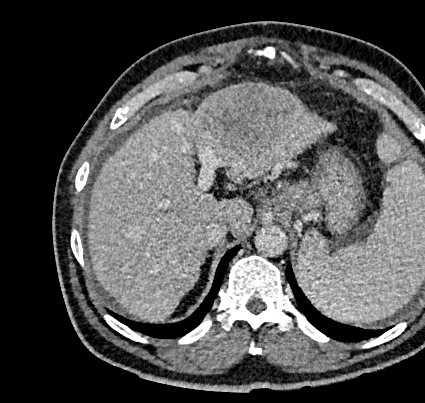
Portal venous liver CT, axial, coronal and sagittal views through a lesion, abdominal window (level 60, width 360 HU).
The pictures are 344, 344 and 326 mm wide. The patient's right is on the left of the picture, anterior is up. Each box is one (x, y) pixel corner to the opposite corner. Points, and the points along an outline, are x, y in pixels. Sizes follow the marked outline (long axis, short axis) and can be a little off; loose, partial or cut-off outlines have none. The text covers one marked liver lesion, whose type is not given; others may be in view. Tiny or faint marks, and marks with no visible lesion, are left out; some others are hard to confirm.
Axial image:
There is an oval hypoattenuating lesion in the left lobe, abutting the liver capsule, measuring about 7.7 x 5.8 cm. It is hypoattenuating to the liver parenchyma by about 25 HU (75 versus 100 HU). Its bounding box is (202, 82) to (295, 154).
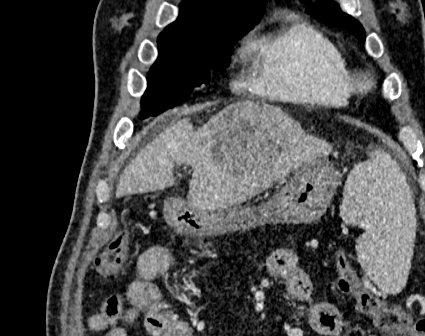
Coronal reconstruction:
7.5 x 6.3 cm. Its bounding box is (200, 104) to (292, 180).
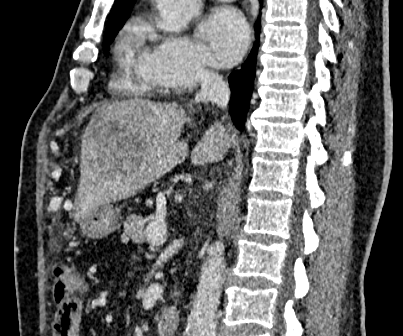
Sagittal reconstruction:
7.1 x 5.7 cm. Position: (82, 103) to (155, 180).
Impression: The lesion is 7.8 x 6.1 x 6.5 cm in extent (transverse x anteroposterior x craniocaudal), about 130 mL.